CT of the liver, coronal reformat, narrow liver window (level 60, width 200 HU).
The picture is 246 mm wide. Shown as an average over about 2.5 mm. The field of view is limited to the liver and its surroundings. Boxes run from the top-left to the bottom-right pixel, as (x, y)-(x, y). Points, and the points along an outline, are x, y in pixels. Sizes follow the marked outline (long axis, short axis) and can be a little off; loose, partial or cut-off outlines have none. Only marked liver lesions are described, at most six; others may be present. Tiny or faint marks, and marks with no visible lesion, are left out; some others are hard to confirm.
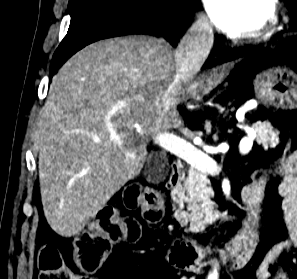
Findings: This plane shows two marked areas that join into one lesion outside it. (1a) Large lobulated faintly hypoattenuating part, mainly in the right lobe, at (135, 124). (1b) Hypoattenuating part, in the liver, at (198, 90). Part 1a is hypoattenuating to the liver parenchyma by about 15 HU (65 versus 80 HU). It is heterogeneous, ranging from about 40 to 100 HU. It may consist of adjoining lesions.